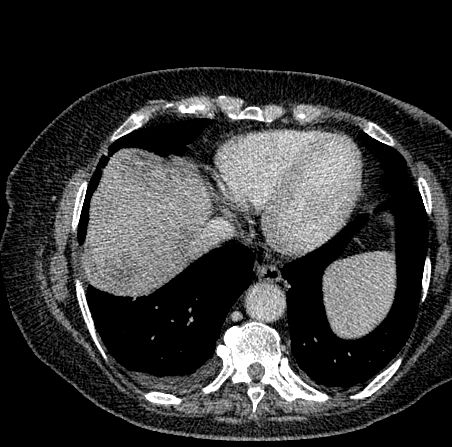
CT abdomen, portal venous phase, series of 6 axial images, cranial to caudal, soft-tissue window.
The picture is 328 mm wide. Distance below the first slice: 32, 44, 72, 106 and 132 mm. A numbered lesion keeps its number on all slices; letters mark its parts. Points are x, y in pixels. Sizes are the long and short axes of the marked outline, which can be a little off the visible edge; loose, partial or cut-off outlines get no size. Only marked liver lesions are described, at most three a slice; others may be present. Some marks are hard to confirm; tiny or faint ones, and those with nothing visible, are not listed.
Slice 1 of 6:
This slice shows at least two marked liver lesions. (1) Hypoattenuating mass in the liver, abutting the liver capsule, at (163, 175). (2) 25 x 22 mm hypoattenuating, poorly enhancing lesion in the right hepatic lobe, at (124, 272). Lesion 1 is hypoattenuating to the liver parenchyma by about 25 HU (55 versus 80 HU).
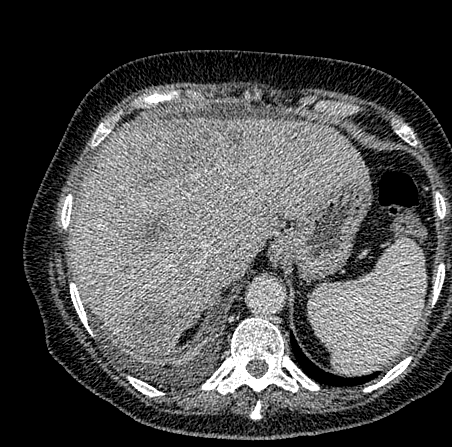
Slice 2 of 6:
This slice shows five marked areas, which belong to three liver lesions. (3) Hypoattenuating mass lesion, mostly in the right hepatic lobe, at (150, 233). (1a) Mildly hypoattenuating part in the liver, at (180, 151). (4) Hypoattenuating mass lesion, in the right lobe, toward the back, at (147, 315). Lesion 3 measures about 65 HU against about 90 HU in the liver around it.
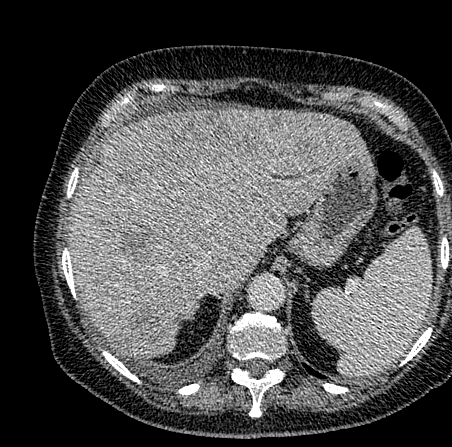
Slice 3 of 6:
At least four marked liver lesions are seen on this slice. (3) Round hypoattenuating focal lesion, 27 x 25 mm, in the right lobe, at (136, 243). (4) Hypoattenuating focal lesion in the right hepatic lobe, posteriorly, at (145, 319). (5) Round hypoattenuating lesion, in the right hepatic lobe, at (125, 177). This slice passes near its upper end. Lesion 3 measures about 65 HU against about 90 HU in the liver around it.
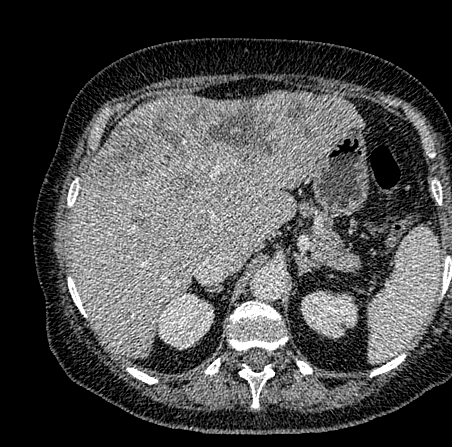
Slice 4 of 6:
There are four marked areas on this slice; they are parts of three liver lesions. (5) Large hypoattenuating mass lesion in the liver, subcapsular, at (246, 127). (6) Hypoattenuating lesion, in the liver, at (183, 183). (7a) 17 x 14 mm poorly enhancing, hypoattenuating part in the left hepatic lobe, at (296, 112). Lesion 5 is hypoattenuating to the liver parenchyma by about 25 HU (60 versus 85 HU). Its outline is notched, as when neighboring lesions touch.
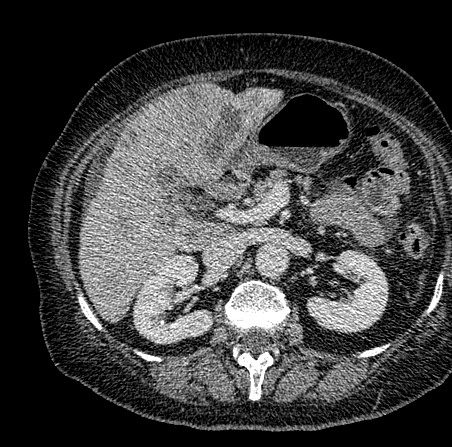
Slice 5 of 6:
There are at least seven marked areas on this slice; they are parts of at least five liver lesions. (5a) Poorly enhancing, hypoattenuating part in the left lobe, at (231, 122). It is larger on the slices above. (8) Hypoattenuating, poorly enhancing lesion, in the liver, at (170, 180). (5b) Faintly hypoattenuating part in the left liver lobe, at (201, 104). This slice passes near its lower end. Part 5a is hypoattenuating to the liver parenchyma by about 45 HU (35 versus 80 HU).
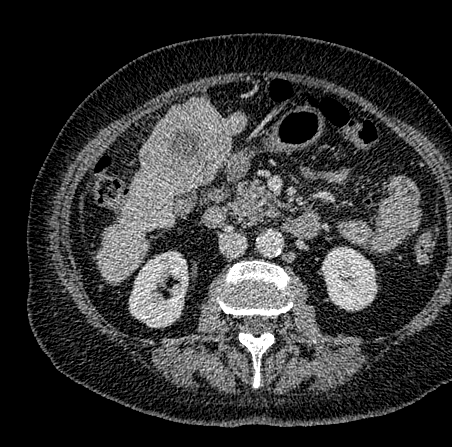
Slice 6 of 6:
(9) Hypoattenuating, poorly enhancing lesion in the liver. It is hypoattenuating to the liver parenchyma by about 30 HU (50 versus 80 HU). Location on the image: (193, 151).
IMPRESSION: More than 15 liver lesions are marked in the scan in both lobes.